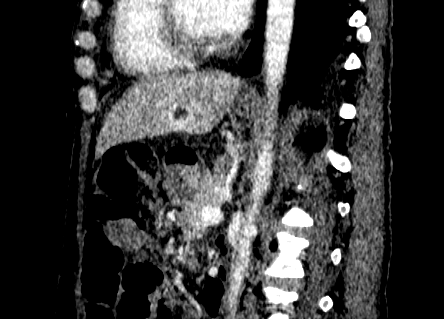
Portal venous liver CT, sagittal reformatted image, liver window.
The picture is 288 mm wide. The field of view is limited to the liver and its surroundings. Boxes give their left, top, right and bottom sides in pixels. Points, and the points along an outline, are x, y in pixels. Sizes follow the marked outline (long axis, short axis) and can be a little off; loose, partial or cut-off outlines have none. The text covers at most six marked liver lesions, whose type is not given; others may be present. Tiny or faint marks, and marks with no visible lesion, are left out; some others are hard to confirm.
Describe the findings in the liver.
There is a hypoattenuating focal lesion in the left liver lobe, measuring about 9 mm.
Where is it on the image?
Its outline runs through (179, 106) (180, 108) (185, 109) (186, 115) (184, 118) (176, 119) (173, 116) (173, 111).